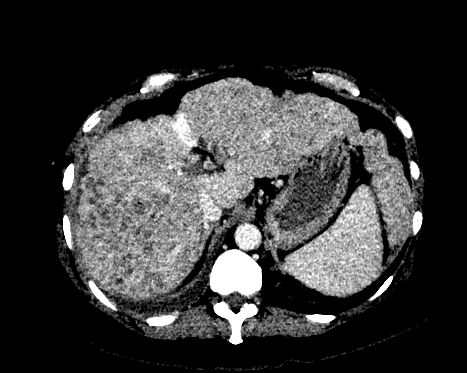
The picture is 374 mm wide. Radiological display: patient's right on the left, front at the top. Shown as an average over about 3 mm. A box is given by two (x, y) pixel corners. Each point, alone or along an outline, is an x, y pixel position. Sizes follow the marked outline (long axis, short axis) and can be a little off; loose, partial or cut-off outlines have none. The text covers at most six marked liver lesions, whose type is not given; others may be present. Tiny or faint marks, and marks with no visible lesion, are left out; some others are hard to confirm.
Liver CT, portal venous phase, axial slice, narrow liver window (level 90, width 160 HU).
{"findings": "This slice shows at least three marked areas, which belong to at least two liver lesions. (1a) Large part with heterogeneous contrast enhancement in the right liver lobe, at (137, 274). (1b) Mildly hypoattenuating part, mainly in the right lobe, at (139, 157). (2) Hypoattenuating lesion, in the left hepatic lobe, at (237, 90). This slice passes near its upper end.", "appearance": "Part 1a's outline is notched, as when neighboring lesions touch.", "impression": "Multiple liver lesions in both lobes."}